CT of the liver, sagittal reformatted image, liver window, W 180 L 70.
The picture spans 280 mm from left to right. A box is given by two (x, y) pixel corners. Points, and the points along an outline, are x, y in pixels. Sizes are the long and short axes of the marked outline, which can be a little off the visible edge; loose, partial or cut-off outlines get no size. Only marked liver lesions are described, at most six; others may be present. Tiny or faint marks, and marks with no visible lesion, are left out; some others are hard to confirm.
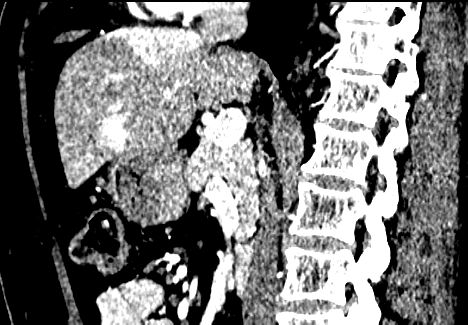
- Findings: This plane shows two marked liver lesions. (1) Hyperattenuating lesion in the left lobe, subcapsular, at (158, 44). This plane passes near its edge. (2) Markedly hyperattenuating lesion, in the left hepatic lobe, at (114, 127).
- Appearance: Lesion 1 is hyperattenuating to the liver parenchyma by about 60 HU (150 versus 90 HU). It is heterogeneous.
- Impression: Two liver lesions in the left lobe on this plane.